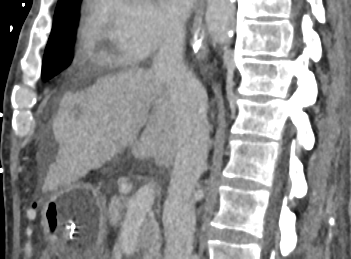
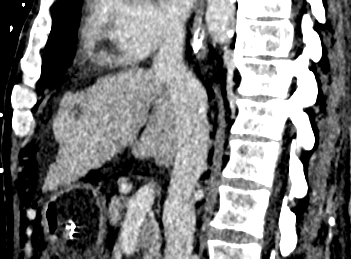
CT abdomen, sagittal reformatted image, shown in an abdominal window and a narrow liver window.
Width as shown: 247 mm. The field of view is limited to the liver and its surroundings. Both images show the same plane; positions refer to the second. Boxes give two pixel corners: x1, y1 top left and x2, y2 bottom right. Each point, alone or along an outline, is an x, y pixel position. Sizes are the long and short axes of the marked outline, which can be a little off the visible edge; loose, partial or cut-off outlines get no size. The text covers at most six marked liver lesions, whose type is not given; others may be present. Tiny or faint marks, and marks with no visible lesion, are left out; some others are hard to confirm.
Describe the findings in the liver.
This plane shows a hypoattenuating lesion in the left lobe, about 8 x 6 mm. At this size it is too small to characterize.
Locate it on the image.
Position: x1=72 y1=105 x2=80 y2=116.